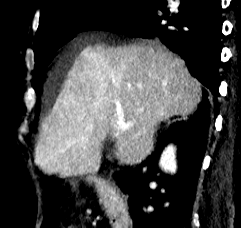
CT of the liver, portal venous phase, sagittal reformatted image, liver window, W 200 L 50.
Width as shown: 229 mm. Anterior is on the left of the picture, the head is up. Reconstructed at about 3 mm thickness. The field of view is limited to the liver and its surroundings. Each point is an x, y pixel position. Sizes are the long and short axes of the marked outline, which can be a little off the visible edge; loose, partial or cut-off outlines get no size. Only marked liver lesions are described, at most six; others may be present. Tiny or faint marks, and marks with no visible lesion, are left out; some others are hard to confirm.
On this image: Large lesion in the liver. Location on the image: (83, 97).
IMPRESSION: Large lesion in the liver on this plane.